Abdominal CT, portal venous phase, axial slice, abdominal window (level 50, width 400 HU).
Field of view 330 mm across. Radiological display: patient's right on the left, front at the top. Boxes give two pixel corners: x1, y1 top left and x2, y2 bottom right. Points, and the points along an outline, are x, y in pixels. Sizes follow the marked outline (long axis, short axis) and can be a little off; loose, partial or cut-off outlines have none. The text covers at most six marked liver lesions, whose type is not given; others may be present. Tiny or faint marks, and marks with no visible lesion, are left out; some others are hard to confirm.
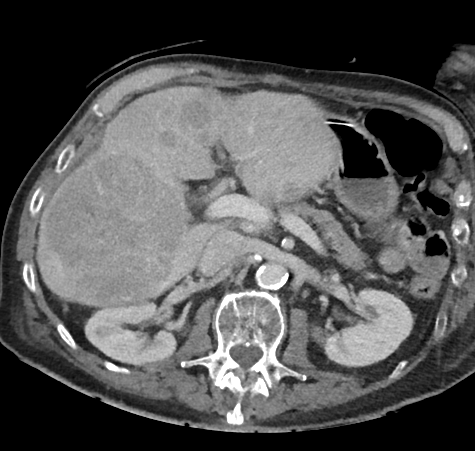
Description: This slice shows four marked areas, which belong to three liver lesions. (1) Rounded hypoattenuating mass, 104 by 96 mm, mostly in the right hepatic lobe, outline 119,155 140,161 150,169 161,186 178,200 183,214 183,228 171,253 169,271 161,281 145,294 121,303 107,303 81,290 77,284 78,272 67,266 59,255 48,247 44,235 44,220 51,204 79,172 99,158. (2a) Rounded hypoattenuating part, 24 by 21 mm, in the left lobe, outline 194,100 200,101 207,106 210,119 208,123 201,128 183,128 180,125 182,107 186,103. (2b) Rounded hypoattenuating part, 13 by 12 mm, in the liver, outline 164,131 172,131 176,134 177,139 174,146 167,146 161,142 160,134. (3) Hypoattenuating lesion in the left lobe, at (290, 188). Lesion 1 measures about 85 HU against about 110 HU in the liver around it.
IMPRESSION: Multiple liver lesions in both lobes, up to 10.4 cm here. All are hypoattenuating to the liver.